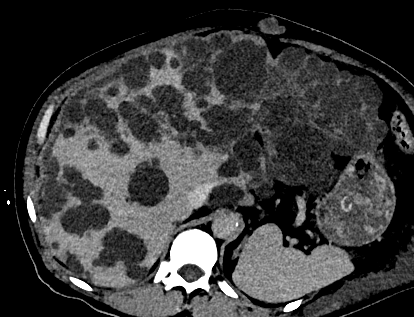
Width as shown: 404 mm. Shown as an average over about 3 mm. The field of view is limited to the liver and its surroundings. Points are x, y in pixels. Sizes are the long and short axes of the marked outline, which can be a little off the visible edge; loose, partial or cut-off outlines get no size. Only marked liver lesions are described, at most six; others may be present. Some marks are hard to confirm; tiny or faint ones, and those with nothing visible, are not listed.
Abdominal CT with intravenous contrast, portal venous phase, axial slice, narrow liver window (level 70, width 180 HU).
On this image: This slice shows eight marked areas, which belong to two liver lesions. (1a) Hypoattenuating part mostly in the left hepatic lobe, 313 x 147 mm overall, at (310, 118). (1b) Hypoattenuating part in the right liver lobe, 86 x 56 mm overall, at (90, 215). (1c) Hypoattenuating part, 56 x 53 mm overall, in the right liver lobe, toward the back, at (119, 246). (1d) 51 x 39 mm oval hypoattenuating part in the liver, at (148, 186). (1e) 37 x 24 mm ovoid hypoattenuating part in the liver, at (225, 195). (1f) Hypoattenuating part, 27 x 12 mm overall, in the right hepatic lobe, toward the back, at (72, 260). Part 1a's attenuation is about 15 HU; the adjacent liver is about 70 HU. It may consist of adjoining lesions.
Summary: Multiple liver lesions in both lobes, up to 31.3 cm here. All are hypoattenuating to the liver.